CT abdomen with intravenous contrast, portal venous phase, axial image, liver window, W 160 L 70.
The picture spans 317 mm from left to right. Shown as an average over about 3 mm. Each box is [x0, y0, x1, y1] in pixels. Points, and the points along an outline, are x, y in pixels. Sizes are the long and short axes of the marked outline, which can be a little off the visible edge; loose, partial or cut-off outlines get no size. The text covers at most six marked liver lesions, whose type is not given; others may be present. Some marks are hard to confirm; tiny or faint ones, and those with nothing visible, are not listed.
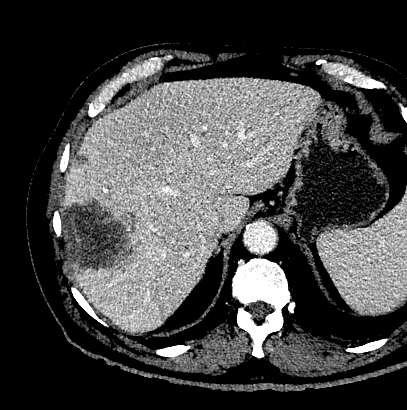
{"findings": "This slice shows two marked liver lesions. (1) 62 x 46 mm poorly enhancing, hypoattenuating mass lesion in the right lobe, within [63, 201, 131, 268]. (2) Oval hypoattenuating, poorly enhancing lesion in the right lobe, at (80, 159). This slice passes near its upper end.", "appearance": "Lesion 1 is hypoattenuating to the liver parenchyma by about 55 HU (35 versus 90 HU).", "impression": "Two liver lesions in the right lobe, the largest 6.2 cm on this slice."}